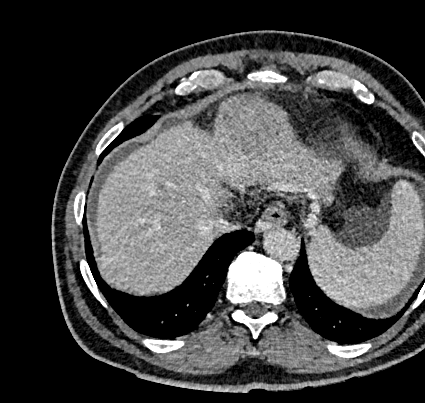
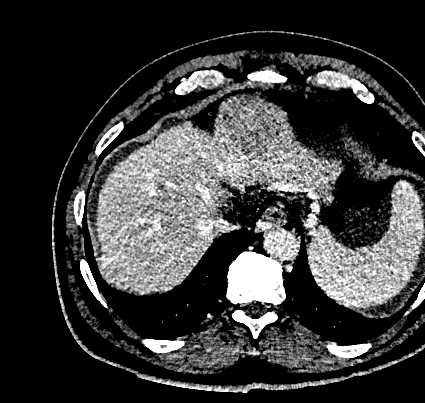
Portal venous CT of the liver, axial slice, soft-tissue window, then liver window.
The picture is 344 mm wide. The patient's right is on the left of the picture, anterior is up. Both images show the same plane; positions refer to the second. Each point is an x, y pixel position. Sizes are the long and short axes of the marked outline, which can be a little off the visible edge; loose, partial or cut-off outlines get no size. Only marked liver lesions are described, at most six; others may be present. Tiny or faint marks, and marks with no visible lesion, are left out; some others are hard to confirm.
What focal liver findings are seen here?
This slice shows a round mildly hypoattenuating mass lesion in the left lobe, about 5.3 x 4.7 cm.
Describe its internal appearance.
It measures about 80 HU against about 95 HU in the liver around it.